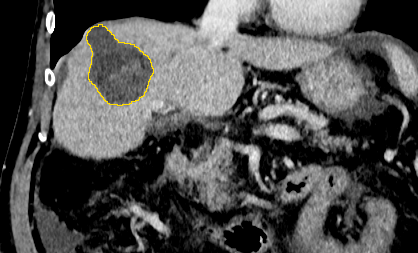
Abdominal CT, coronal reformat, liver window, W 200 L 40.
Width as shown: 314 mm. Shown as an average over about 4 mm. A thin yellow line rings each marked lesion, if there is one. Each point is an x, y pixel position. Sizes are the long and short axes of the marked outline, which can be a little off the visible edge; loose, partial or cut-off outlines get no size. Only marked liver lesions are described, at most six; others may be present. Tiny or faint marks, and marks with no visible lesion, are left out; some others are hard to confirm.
{"findings": "There is a hypoattenuating lesion in the right liver lobe, measuring about 63 x 44 mm.", "appearance": "It is hypoattenuating to the liver parenchyma by about 60 HU (10 versus 70 HU). Its margin is well defined.", "impression": "Hypoattenuating lesion in the right liver lobe, 6.3 cm on this plane."}